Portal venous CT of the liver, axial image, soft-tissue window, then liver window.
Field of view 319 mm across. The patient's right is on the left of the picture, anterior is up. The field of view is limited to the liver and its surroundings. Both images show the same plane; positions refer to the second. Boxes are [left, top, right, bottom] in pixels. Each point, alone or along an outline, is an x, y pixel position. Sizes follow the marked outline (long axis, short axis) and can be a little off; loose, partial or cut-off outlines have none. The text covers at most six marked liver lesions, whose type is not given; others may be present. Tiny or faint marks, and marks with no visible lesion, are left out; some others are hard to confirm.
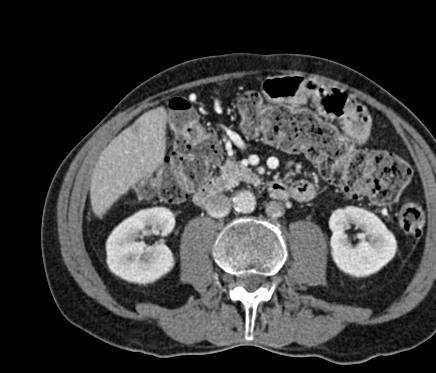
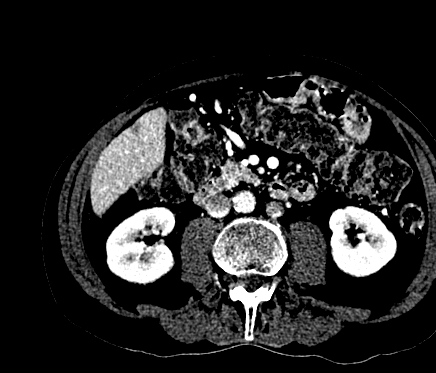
{"findings": "This slice shows a hypoattenuating lesion in the right hepatic lobe, subcapsular, about 0.8 x 0.6 cm. At this size it is too small to characterize.", "position": "Its bounding box is [131, 123, 141, 131].", "impression": "Hypoattenuating lesion in the right hepatic lobe, up to 8 mm here."}